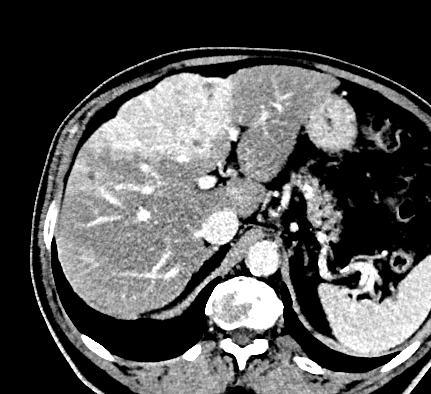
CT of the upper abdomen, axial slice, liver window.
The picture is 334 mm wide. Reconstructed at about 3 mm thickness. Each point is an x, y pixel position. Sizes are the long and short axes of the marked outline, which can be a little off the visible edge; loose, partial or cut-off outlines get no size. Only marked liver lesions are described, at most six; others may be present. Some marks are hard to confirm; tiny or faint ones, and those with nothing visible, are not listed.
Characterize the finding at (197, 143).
Lesion in the left lobe, about 0.7 x 0.5 cm. At this size it is too small to characterize.
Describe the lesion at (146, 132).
Mass in the liver. It may consist of adjoining lesions.